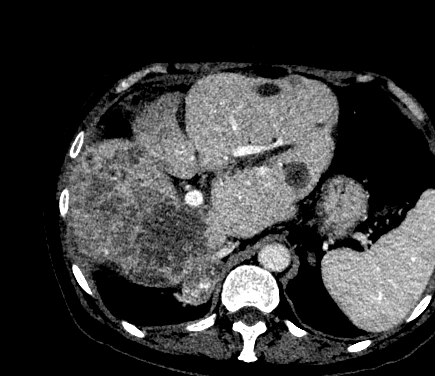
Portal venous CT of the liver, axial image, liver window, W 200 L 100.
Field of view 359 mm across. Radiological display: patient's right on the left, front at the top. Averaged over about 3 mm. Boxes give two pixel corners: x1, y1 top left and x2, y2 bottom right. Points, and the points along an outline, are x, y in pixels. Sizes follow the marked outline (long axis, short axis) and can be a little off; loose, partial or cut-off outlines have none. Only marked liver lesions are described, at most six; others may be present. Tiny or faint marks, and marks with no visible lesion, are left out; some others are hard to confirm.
On this image: There are at least six marked areas on this slice; they are parts of at least four liver lesions. (1a) Lobulated hypoattenuating part, 12.3 x 10.1 cm overall, mostly in the right hepatic lobe, outline 134,145 143,149 143,155 137,163 122,169 145,176 167,198 207,209 208,250 169,285 145,285 132,279 128,272 93,266 82,260 72,246 70,222 76,201 84,190 79,176 95,173 114,155. (2) Rounded hypoattenuating, poorly enhancing focal lesion, 2.5 x 2.2 cm, in the left lobe, outline 292,162 303,163 308,169 310,177 308,183 303,188 297,191 294,190 285,180 284,165. (3) 1.9 x 1.3 cm hypoattenuating lesion in the left liver lobe, outline 264,81 272,81 278,86 279,91 269,96 262,96 259,94 257,91 257,87 259,84. (1b) Part in the right lobe, at (195, 278). (4) 1.0 x 0.8 cm round hypoattenuating lesion in the left lobe, outline 292,77 297,77 300,80 300,82 295,86 291,85 289,82 290,78. (1c) 0.6 cm hypoattenuating part in the right lobe, within x1=86 y1=154 x2=92 y2=160. Part 1a's attenuation is about 75 HU; the adjacent liver is about 105 HU. It shows heterogeneous contrast enhancement, from about 40 to 110 HU. Its outline is notched, as when neighboring lesions touch.
Summary: Multiple liver lesions in both lobes, up to 12.3 cm here.